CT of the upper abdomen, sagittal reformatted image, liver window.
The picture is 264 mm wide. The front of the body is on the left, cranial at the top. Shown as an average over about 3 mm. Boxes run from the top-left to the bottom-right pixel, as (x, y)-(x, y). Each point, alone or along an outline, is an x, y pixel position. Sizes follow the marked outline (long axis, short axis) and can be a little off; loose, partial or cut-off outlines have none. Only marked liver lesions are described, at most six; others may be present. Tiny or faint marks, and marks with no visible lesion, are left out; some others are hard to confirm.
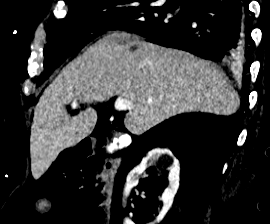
On this image: There is a hypoattenuating focal lesion in the right hepatic lobe, measuring about 9 x 6 mm. At this size it is too small to characterize. Its outline runs through (132, 45) (137, 45) (137, 48) (133, 51) (130, 50) (130, 46).
Impression: Hypoattenuating focal lesion in the right hepatic lobe, 9 mm on this plane.